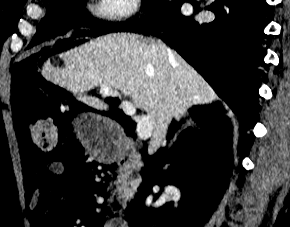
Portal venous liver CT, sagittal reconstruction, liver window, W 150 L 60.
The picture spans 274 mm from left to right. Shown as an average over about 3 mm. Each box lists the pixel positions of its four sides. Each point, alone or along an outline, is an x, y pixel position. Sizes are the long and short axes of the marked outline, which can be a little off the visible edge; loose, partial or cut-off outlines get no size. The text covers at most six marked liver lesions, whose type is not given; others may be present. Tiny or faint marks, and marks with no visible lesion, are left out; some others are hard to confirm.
Ovoid hypoattenuating lesion in the left hepatic lobe, abutting the liver capsule, about 1.6 x 1.2 cm. Its attenuation is about 10 HU; the adjacent liver is about 80 HU. It is well circumscribed. Position: left=50, top=56, right=64, bottom=68.